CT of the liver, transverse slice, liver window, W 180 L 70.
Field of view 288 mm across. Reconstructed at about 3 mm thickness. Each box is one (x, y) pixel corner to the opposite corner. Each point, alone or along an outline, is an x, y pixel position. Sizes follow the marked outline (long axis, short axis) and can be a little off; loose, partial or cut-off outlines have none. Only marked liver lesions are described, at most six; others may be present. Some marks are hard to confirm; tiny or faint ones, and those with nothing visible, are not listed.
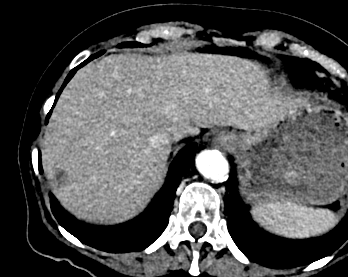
- Findings: There is a hypoattenuating lesion in the right liver lobe.
- Appearance: It measures about 60 HU against about 85 HU in the liver around it.
- Position: (60, 178).
- Impression: Hypoattenuating lesion in the right liver lobe.